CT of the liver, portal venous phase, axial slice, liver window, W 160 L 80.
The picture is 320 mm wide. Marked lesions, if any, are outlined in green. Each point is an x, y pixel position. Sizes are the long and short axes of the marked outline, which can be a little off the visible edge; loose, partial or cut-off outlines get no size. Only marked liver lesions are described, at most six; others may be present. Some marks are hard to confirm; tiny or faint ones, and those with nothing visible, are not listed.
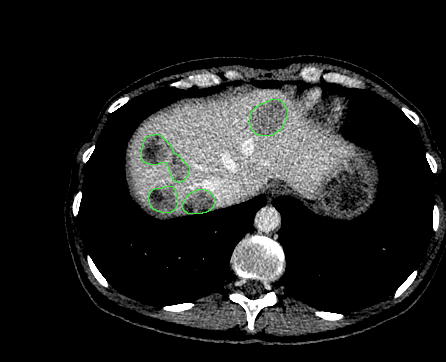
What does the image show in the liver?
This slice shows four marked areas, which belong to three liver lesions. (1) Lobulated hypoattenuating lesion, 40 by 21 mm overall, in the liver, at (155, 150). (2) 29 by 23 mm hypoattenuating lesion in the left liver lobe, at (268, 118). (3a) Rounded hypoattenuating, poorly enhancing part, 21 by 20 mm, in the right liver lobe, at (165, 200). (3b) 23 by 16 mm ovoid hypoattenuating part in the liver, subcapsular, at (200, 201).
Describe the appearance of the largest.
Lesion 1 is hypoattenuating to the liver parenchyma by about 35 HU (65 versus 100 HU). It is partially enhancing, ranging from about 30 to 95 HU. It could be a cluster of lesions or two adjacent lesions that have merged.